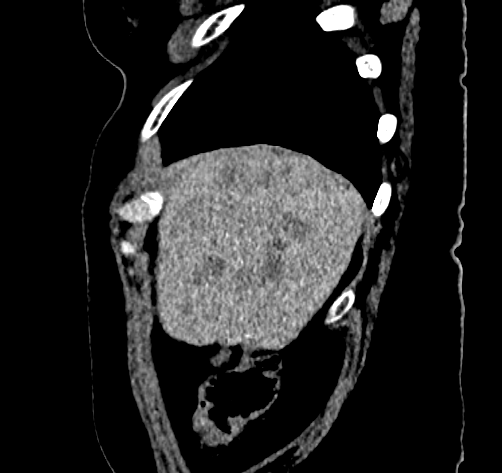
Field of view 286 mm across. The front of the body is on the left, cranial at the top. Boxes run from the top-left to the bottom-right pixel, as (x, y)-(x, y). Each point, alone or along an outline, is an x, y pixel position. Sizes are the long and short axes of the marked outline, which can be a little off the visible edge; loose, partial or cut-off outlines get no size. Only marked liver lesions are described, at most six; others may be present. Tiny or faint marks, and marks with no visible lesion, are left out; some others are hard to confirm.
Portal venous CT of the liver, sagittal reconstruction, liver window, W 160 L 70.
{"findings": "At least five marked liver lesions are seen on this plane. (1) 27 by 14 mm hypoattenuating focal lesion in the right hepatic lobe, outline (275, 238) (281, 238) (286, 245) (281, 254) (284, 269) (278, 283) (267, 283) (262, 280) (259, 270) (262, 258) (270, 242). (2) Hypoattenuating lesion, in the right liver lobe, at (213, 265). (3) Hypoattenuating focal lesion, 17 by 12 mm, in the right lobe, outline (286, 217) (295, 217) (307, 224) (309, 230) (305, 239) (299, 241) (284, 229) (283, 223). (4) Faintly hypoattenuating lesion in the right hepatic lobe, at (245, 276). (5) Hypoattenuating lesion, in the right hepatic lobe, at (226, 175). Only its margin lies in this plane.", "appearance": "Lesion 1 is hypoattenuating to the liver parenchyma by about 25 HU (55 versus 80 HU).", "impression": "Multiple liver lesions in the right lobe. All are hypoattenuating to the liver."}